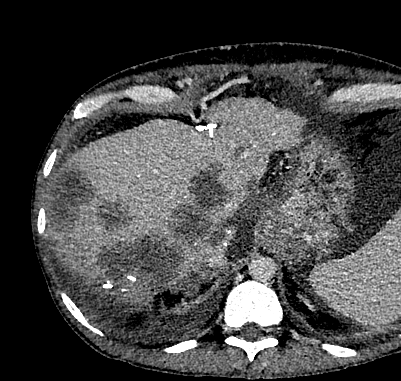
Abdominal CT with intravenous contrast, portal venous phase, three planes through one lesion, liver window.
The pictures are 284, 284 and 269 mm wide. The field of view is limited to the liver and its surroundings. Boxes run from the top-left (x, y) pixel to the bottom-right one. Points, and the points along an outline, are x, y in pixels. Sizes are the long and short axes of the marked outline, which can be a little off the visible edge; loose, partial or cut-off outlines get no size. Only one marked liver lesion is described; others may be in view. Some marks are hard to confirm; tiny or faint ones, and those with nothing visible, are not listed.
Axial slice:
Oval poorly enhancing, hypoattenuating lesion in the right hepatic lobe, about 4.8 x 3.3 cm. Its attenuation is about 40 HU; the adjacent liver is about 75 HU. Its bounding box is (46, 166) to (95, 231).
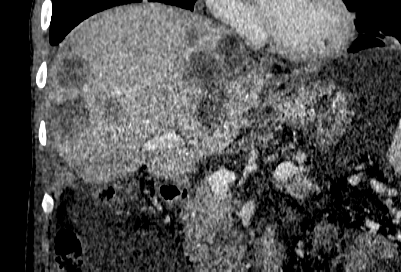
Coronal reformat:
6.0 x 3.1 cm overall. It lies within (47, 55) to (90, 139).
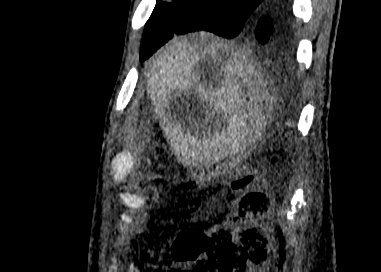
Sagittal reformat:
6.7 x 4.6 cm overall. Its bounding box is (164, 47) to (230, 139).
Conclusion: The lesion is 3.5 x 4.9 x 6.8 cm in extent (transverse x anteroposterior x craniocaudal), about 37 mL.